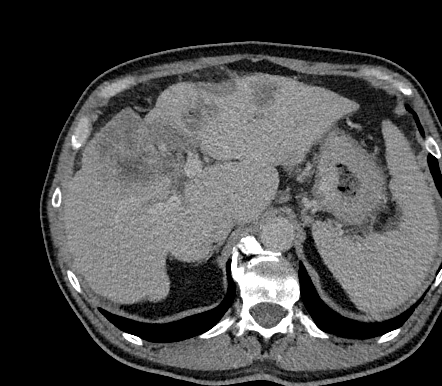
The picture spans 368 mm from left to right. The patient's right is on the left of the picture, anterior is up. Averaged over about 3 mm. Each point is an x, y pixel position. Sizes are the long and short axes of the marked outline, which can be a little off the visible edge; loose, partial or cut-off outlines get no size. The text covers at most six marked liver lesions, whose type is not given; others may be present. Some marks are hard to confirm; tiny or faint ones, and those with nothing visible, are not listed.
CT of the upper abdomen, transverse slice, abdominal window (level 60, width 360 HU).
- Findings: One marked liver lesion appears as at least two separate parts on this slice. (1a) Large hypoattenuating part, in the liver, at (128, 152). (1b) 25 by 23 mm hypoattenuating part in the left liver lobe, at (264, 92).
- Appearance: Part 1a is hypoattenuating to the liver parenchyma by about 35 HU (45 versus 80 HU). Its outline is notched, as when neighboring lesions touch.